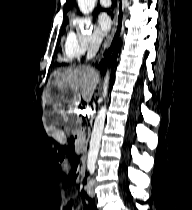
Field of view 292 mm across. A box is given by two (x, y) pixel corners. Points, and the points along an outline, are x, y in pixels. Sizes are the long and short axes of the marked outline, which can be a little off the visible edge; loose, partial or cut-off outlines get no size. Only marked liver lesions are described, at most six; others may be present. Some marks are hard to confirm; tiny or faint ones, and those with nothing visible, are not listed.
Portal venous liver CT, sagittal reformatted image, narrow liver window (level 100, width 180 HU).
- Findings: A hypoattenuating lesion is seen mainly in the left lobe; it measures about 92 by 47 mm overall on this plane.
- Appearance: It measures about 70 HU against about 105 HU in the liver around it. It could be a cluster of lesions or two adjacent lesions that have merged.
- Position: Its edge follows (52, 75) (56, 76) (58, 82) (61, 85) (67, 85) (73, 92) (70, 108) (64, 113) (68, 114) (69, 116) (76, 117) (78, 125) (74, 130) (68, 133) (64, 130) (55, 130) (54, 132) (50, 126) (45, 124) (44, 106) (49, 96) (48, 87) (50, 77).
- Impression: Hypoattenuating lesion mainly in the left lobe, up to 9.2 cm here.